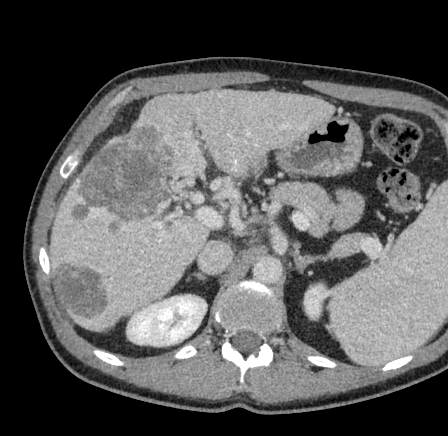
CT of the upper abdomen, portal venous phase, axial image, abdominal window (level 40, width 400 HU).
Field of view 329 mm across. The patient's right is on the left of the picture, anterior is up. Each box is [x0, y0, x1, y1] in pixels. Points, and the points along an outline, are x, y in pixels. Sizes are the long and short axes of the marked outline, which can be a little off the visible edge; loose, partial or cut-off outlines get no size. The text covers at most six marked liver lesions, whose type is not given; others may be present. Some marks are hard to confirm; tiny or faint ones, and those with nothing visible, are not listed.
On this image: This slice shows three marked areas, which belong to two liver lesions. (1a) Hypoattenuating part, 88 by 60 mm, mostly in the right hepatic lobe, subcapsular, within [72, 125, 172, 220]. (2) 46 by 34 mm ovoid hypoattenuating lesion in the right hepatic lobe, toward the back, within [54, 264, 106, 318]. (1b) Hypoattenuating part, 9 by 7 mm, in the right liver lobe, within [109, 221, 118, 232]. Part 1a measures about 50 HU against about 115 HU in the liver around it. It enhances only in part, measuring from about 25 to 85 HU. Its margin is well defined.
IMPRESSION: Multiple liver lesions in the right lobe, up to 8.8 cm here. All are hypoattenuating to the liver.